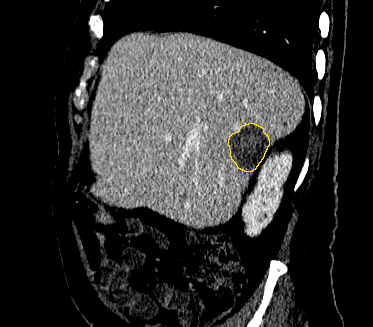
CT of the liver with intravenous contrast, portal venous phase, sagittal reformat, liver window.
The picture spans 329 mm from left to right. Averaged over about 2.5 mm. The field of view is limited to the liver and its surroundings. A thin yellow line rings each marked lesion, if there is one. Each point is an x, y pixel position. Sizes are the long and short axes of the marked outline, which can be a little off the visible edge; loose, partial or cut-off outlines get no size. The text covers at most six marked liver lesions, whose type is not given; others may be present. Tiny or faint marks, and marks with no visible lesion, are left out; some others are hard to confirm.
Findings: Hypoattenuating mass in the right lobe, toward the back, about 4.2 x 3.5 cm. Its attenuation is about 40 HU; the adjacent liver is about 95 HU. Its margin is well defined.
Summary: Hypoattenuating mass, 4.2 cm, in the right lobe.